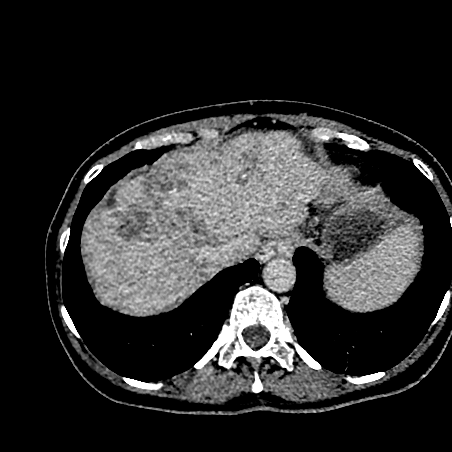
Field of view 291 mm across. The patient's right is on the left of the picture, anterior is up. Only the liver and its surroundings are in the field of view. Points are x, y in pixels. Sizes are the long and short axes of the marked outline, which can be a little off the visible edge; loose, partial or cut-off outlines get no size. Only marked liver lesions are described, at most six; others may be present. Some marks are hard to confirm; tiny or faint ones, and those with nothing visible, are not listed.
Portal venous abdominal CT, axial slice, liver window.
Findings: Two focal liver lesions are marked on this slice. (1) Lobulated hypoattenuating mass lesion mainly in the right lobe, at (151, 213). (2) Hypoattenuating lesion, in the left hepatic lobe, at (248, 160). Lesion 1 measures about 70 HU against about 90 HU in the liver around it. It enhances unevenly, from about 40 to 95 HU. Its outline is notched, as when neighboring lesions touch.
Impression: Multiple liver lesions in both lobes.